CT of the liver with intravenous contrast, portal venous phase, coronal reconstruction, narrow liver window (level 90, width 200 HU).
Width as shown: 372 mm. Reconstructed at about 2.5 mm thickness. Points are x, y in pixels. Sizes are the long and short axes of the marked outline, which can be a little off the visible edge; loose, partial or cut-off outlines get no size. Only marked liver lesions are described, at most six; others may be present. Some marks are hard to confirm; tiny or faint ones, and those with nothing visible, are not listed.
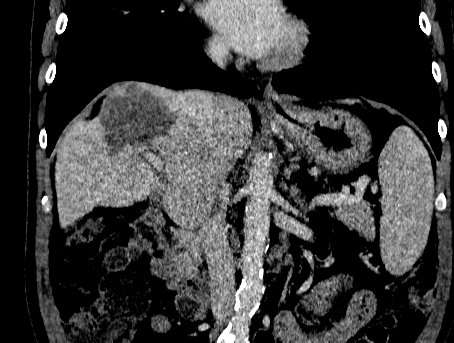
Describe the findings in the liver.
There is a poorly enhancing, hypoattenuating lesion in the right lobe, measuring about 6.1 x 5.8 cm.
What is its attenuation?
Its attenuation is about 55 HU; the adjacent liver is about 100 HU.